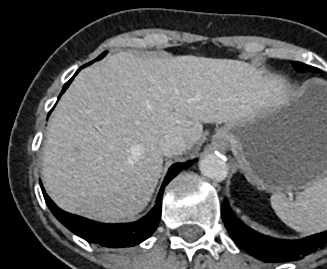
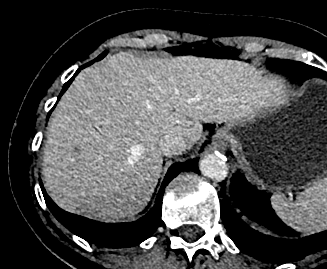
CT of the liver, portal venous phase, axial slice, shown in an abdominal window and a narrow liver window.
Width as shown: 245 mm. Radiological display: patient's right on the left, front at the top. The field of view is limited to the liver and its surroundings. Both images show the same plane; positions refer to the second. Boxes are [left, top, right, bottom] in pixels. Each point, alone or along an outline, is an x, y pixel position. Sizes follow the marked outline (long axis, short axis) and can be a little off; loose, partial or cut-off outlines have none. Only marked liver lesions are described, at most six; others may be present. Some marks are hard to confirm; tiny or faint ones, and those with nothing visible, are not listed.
- Findings: There is a hypoattenuating focal lesion in the right lobe. This slice passes near its upper end.
- Position: It lies at (76, 149).
- Impression: Hypoattenuating focal lesion in the right lobe.